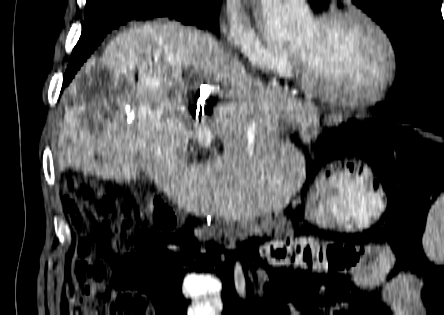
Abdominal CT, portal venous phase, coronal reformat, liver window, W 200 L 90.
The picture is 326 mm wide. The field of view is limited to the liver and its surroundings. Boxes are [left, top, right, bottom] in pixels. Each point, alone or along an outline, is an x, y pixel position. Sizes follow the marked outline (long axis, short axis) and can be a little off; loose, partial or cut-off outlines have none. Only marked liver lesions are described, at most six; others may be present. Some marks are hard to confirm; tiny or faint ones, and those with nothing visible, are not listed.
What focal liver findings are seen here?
Three marked liver lesions are seen on this plane. (1) Lobulated hypoattenuating lesion in the right lobe, at (101, 104). This plane passes near its edge. (2) Lesion, in the liver, at (186, 95). (3) Hypoattenuating, poorly enhancing focal lesion, in the left liver lobe, at (284, 131).
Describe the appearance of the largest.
Lesion 1's attenuation is about 75 HU; the adjacent liver is about 110 HU. It shows heterogeneous contrast enhancement, from about 45 to 105 HU. Its outline is notched, as when neighboring lesions touch.